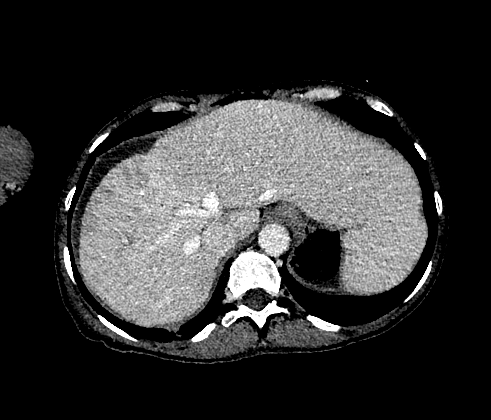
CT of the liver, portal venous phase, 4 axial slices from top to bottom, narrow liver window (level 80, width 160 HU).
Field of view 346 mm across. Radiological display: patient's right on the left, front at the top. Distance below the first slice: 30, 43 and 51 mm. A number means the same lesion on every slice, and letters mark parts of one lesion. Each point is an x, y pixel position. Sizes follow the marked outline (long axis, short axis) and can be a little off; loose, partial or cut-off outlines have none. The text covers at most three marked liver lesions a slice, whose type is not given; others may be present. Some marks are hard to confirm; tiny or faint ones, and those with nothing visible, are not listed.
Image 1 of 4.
No liver lesion is outlined on this slice.
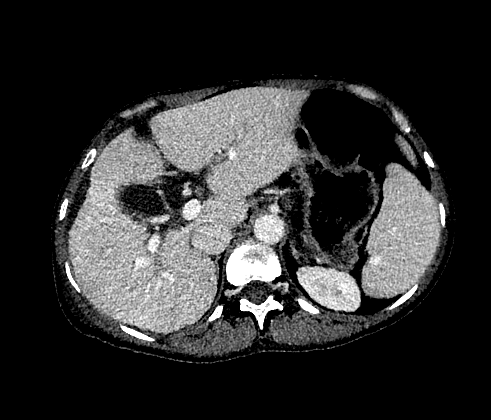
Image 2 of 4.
No liver lesion is outlined on this slice.
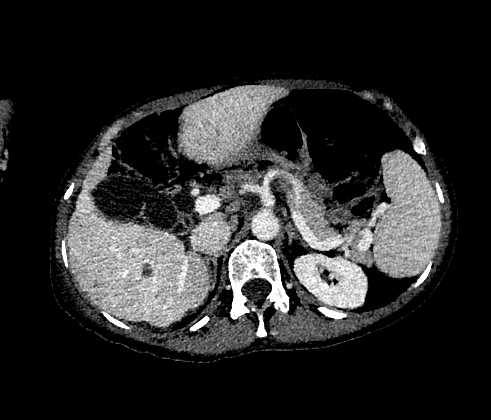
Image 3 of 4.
(1) Hypoattenuating lesion in the right hepatic lobe, posteriorly. This slice passes near its upper end. Position: (146, 270).
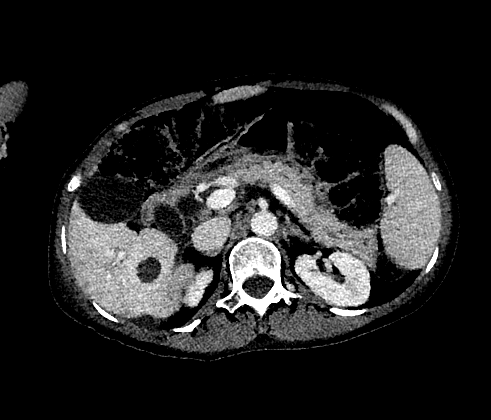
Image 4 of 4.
(1) There is a round hypoattenuating lesion in the right lobe, toward the back, measuring about 19 x 17 mm. It is hypoattenuating to the liver parenchyma by about 80 HU (30 versus 110 HU). It is well defined.
Summary: One marked liver lesion is seen on these slices in the right lobe. It has a longest axial diameter of 19 mm over all slices, spans 16 mm from top to bottom and holds about 2.6 mL.